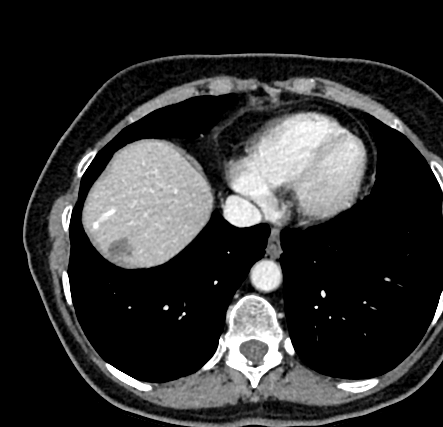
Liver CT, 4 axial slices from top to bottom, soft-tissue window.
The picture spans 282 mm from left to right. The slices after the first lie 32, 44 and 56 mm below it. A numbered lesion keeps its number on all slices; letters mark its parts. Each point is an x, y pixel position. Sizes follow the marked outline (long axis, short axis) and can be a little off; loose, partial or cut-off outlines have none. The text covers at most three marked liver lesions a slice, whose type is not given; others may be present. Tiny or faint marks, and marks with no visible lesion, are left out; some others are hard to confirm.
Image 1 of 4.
(1) There is a round hypoattenuating focal lesion in the right lobe, measuring about 1.6 x 1.3 cm. Its attenuation is about 50 HU; the adjacent liver is about 125 HU. It is well circumscribed.
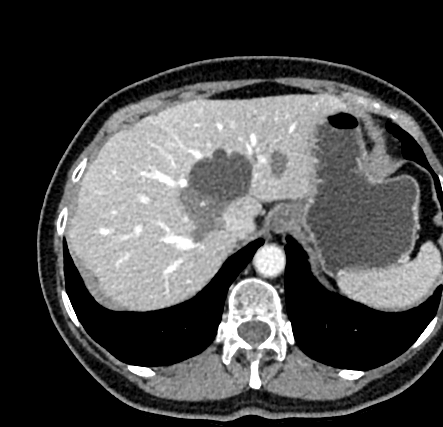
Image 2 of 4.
Two focal liver lesions are marked on this slice. (2) Hypoattenuating lesion, 6.1 x 3.8 cm, in the liver, at (214, 183). (3) 1.7 x 1.2 cm oval hypoattenuating focal lesion in the left liver lobe, at (278, 161). Lesion 2's attenuation is about 20 HU; the adjacent liver is about 130 HU. It is heterogeneous, ranging from about -5 to 70 HU.
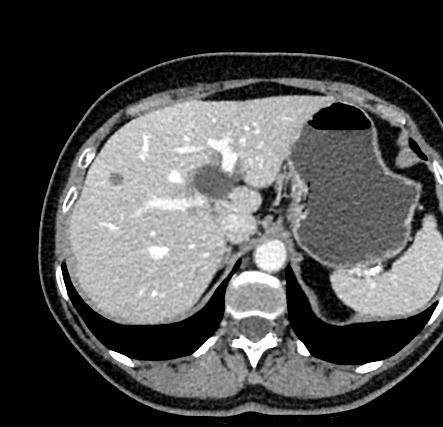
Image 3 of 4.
Two marked liver lesions are seen on this slice. (2) Hypoattenuating lesion, in the liver, at (212, 181). (4) Hypoattenuating focal lesion, 0.9 cm, in the right hepatic lobe, at (116, 179). Lesion 2's attenuation is about 20 HU; the adjacent liver is about 130 HU. Its margin is well defined.
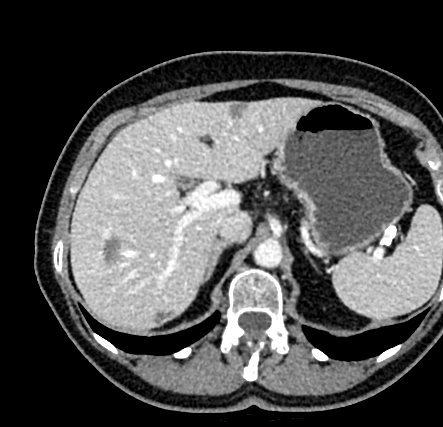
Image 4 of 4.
This slice shows three marked liver lesions. (5) 1.8 x 1.1 cm oval hypoattenuating lesion in the right lobe, at (111, 251). (6) Hypoattenuating lesion in the right liver lobe, posteriorly, at (162, 317). (7) 1.1 x 1.0 cm rounded hypoattenuating focal lesion in the left hepatic lobe, subcapsular, at (236, 110). Lesion 5's attenuation is about 60 HU; the adjacent liver is about 140 HU. Its margin is well defined.
IMPRESSION: These slices show seven marked liver lesions in both lobes.